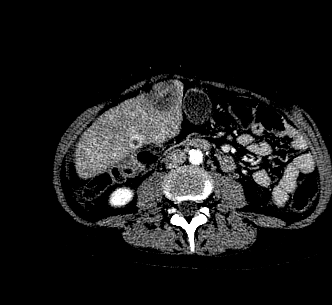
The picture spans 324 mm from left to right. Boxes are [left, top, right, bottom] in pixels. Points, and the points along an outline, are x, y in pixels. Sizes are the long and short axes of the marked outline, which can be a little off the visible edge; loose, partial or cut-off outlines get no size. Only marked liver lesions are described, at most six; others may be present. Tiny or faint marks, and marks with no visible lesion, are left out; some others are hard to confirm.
Abdominal CT, axial slice, liver window, W 160 L 80.
- Findings: Two marked liver lesions are seen on this slice. (1) Hypoattenuating lesion, 3.4 x 2.7 cm, in the liver, within [145, 83, 178, 111]. (2) Slightly hypoattenuating focal lesion, 1.2 x 1.1 cm, in the right lobe, within [129, 138, 139, 147].
- Appearance: Lesion 1 is hypoattenuating to the liver parenchyma by about 25 HU (55 versus 80 HU).
- Impression: Multiple liver lesions, up to 3.4 cm here.